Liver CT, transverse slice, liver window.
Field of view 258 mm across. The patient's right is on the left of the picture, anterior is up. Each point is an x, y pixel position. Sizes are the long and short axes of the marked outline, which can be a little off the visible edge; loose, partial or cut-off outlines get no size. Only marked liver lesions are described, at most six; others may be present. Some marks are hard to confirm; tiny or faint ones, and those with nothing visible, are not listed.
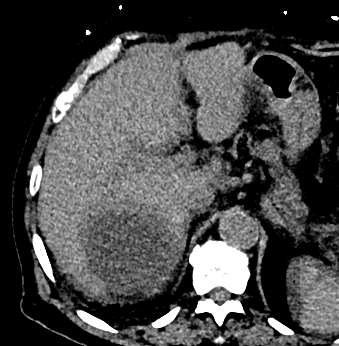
This slice shows a rounded focal lesion in the right lobe, about 71 by 69 mm.